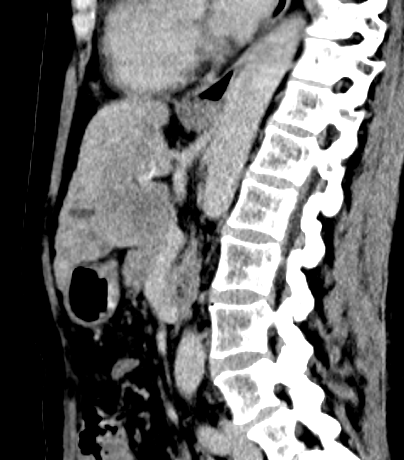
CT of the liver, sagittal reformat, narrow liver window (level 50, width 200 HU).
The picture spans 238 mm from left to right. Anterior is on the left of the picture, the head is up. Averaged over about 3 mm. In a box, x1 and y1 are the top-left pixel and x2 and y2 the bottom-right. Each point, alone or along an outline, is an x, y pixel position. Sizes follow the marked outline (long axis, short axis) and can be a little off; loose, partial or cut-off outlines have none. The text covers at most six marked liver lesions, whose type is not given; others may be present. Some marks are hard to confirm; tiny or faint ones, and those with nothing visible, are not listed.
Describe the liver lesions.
A large lobulated heterogeneous lesion is seen mainly in the left lobe.
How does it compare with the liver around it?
It may consist of adjoining lesions.
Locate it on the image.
It lies at (133, 206).